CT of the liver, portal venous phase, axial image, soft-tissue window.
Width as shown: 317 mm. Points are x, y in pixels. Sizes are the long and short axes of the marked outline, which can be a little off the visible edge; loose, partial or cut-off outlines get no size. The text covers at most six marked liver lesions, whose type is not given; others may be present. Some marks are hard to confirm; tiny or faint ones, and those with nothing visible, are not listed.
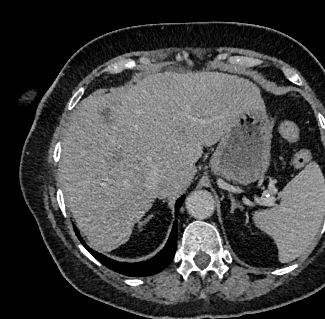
Description: At least two marked liver lesions are seen on this slice. (1) Poorly enhancing, hypoattenuating lesion, in the liver, at (107, 114). (2) Hypoattenuating focal lesion in the right liver lobe, at (115, 157). Lesion 1's attenuation is about 45 HU; the adjacent liver is about 80 HU.
Impression: Multiple liver lesions.